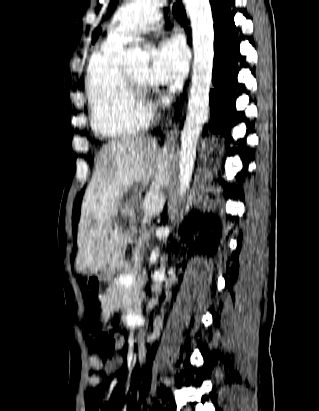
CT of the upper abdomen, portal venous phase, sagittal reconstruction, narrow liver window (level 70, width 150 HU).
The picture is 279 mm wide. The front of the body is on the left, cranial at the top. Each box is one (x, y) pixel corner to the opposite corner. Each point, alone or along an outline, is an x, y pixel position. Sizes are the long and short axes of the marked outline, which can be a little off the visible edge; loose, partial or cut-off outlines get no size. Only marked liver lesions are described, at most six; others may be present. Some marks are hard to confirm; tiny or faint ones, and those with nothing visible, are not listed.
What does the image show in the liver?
A hypoattenuating lesion is seen in the left liver lobe.
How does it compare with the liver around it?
It is hypoattenuating to the liver parenchyma by about 35 HU (60 versus 95 HU). It could be a cluster of lesions or two adjacent lesions that have merged.
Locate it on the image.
It lies at (132, 199).